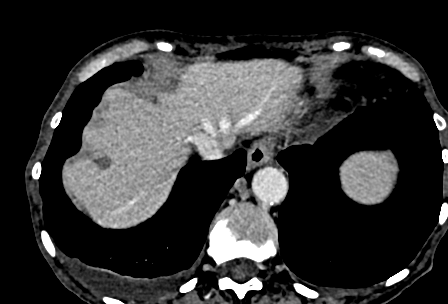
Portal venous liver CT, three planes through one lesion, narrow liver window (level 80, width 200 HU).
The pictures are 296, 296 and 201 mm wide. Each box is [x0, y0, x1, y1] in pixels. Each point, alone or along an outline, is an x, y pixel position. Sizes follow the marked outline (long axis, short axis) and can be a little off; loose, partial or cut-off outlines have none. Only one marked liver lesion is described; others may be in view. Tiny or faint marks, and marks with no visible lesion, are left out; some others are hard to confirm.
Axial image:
This slice shows a poorly enhancing, hypoattenuating lesion in the right lobe, about 13 x 11 mm. It is hypoattenuating to the liver parenchyma by about 50 HU (50 versus 100 HU). Its outline runs through 99,154 105,154 111,159 112,162 109,167 100,169 93,162 93,158.
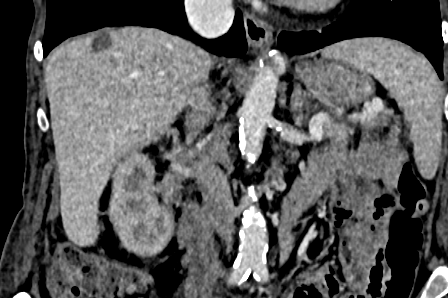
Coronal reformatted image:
17 x 13 mm. Its edge follows 100,30 107,30 111,36 112,43 108,49 93,51 92,41 96,33.
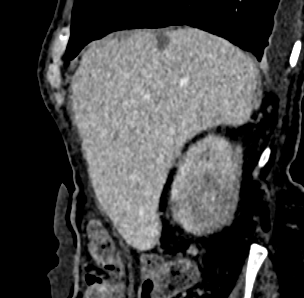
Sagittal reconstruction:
14 x 10 mm. Its outline runs through 157,30 164,30 165,34 169,38 169,43 165,49 162,49 161,51 155,46 153,37 153,33.
Conclusion: The lesion has a longest axial diameter of 14 mm over all slices, spans 15 mm from top to bottom and holds about 1 mL.